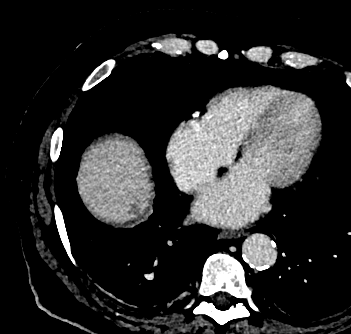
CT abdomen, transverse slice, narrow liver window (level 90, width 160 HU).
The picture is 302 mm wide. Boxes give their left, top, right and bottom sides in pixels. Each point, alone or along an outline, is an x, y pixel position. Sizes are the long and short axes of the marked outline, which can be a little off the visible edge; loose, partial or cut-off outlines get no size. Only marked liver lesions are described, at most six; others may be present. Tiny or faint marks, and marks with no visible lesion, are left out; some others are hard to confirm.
On this image: Round hypoattenuating lesion in the right hepatic lobe, about 11 x 9 mm. Its attenuation is about 75 HU; the adjacent liver is about 105 HU. Its outline runs through (133, 203) (136, 203) (139, 206) (139, 211) (137, 214) (132, 214) (129, 212) (130, 205).
Impression: Round hypoattenuating lesion in the right hepatic lobe, 1.1 cm on this slice.